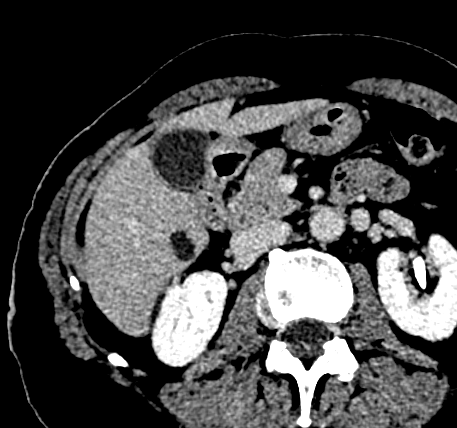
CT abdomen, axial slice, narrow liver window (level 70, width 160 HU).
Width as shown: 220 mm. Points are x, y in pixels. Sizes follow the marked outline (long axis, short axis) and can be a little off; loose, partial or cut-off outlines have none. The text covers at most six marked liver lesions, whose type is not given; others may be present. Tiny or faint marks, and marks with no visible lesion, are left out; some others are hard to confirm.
On this image: There is an ovoid hypoattenuating lesion in the right liver lobe, measuring about 14 x 11 mm. Its attenuation is about 5 HU; the adjacent liver is about 85 HU. It is well defined. It lies at (183, 247).
IMPRESSION: Ovoid hypoattenuating lesion in the right liver lobe, 1.4 cm on this slice.